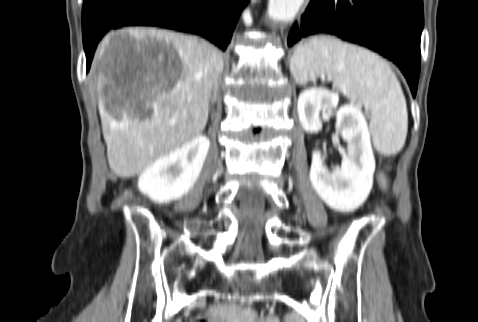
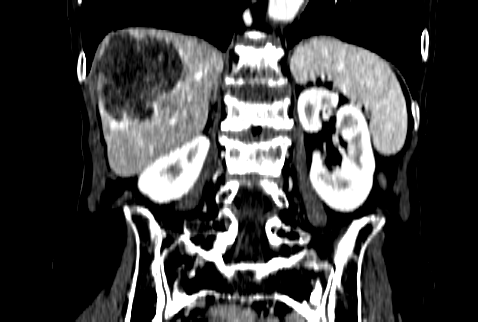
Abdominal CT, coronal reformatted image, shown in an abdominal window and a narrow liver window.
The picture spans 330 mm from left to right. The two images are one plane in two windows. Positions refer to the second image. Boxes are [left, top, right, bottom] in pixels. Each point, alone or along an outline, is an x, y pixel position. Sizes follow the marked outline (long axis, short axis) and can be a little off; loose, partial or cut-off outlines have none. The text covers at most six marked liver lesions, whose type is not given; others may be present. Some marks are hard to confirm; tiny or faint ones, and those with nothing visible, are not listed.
This plane shows a hypoattenuating mass lesion in the right liver lobe, about 67 by 57 mm. Its attenuation is about 55 HU; the adjacent liver is about 145 HU. It is heterogeneous, ranging from about 25 to 90 HU. Position: [96, 29, 183, 121].